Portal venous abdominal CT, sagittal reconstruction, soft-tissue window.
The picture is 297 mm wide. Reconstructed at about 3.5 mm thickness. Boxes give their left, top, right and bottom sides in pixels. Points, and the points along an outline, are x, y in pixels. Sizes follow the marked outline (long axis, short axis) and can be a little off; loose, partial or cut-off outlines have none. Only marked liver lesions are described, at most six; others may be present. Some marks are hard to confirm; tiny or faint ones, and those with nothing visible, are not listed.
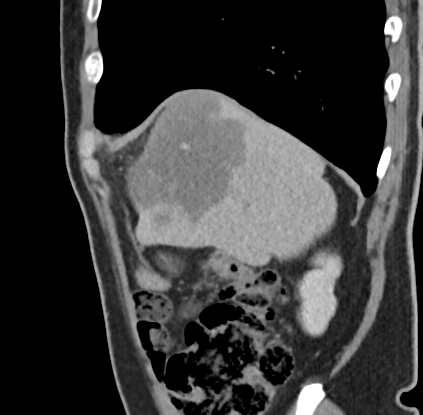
{"findings": "This plane shows a large hypoattenuating, poorly enhancing mass in the right hepatic lobe, subcapsular.", "appearance": "Its attenuation is about 45 HU; the adjacent liver is about 100 HU.", "position": "(188, 164).", "impression": "Large hypoattenuating, poorly enhancing mass in the right hepatic lobe."}